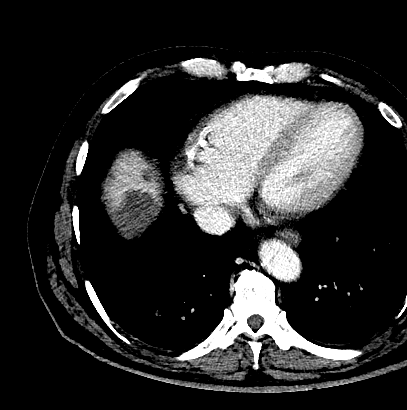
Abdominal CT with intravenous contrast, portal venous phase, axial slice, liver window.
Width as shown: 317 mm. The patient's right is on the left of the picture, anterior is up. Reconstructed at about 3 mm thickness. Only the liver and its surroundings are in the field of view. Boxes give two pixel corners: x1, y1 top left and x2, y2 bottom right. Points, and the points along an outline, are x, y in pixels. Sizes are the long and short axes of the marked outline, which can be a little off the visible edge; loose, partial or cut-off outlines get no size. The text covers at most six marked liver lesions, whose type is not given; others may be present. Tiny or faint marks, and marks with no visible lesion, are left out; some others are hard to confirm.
Two focal liver lesions are marked on this slice. (1) Round poorly enhancing, hypoattenuating lesion, in the right hepatic lobe, at (138, 210). It is larger on the slices below. (2) Round hypoattenuating, poorly enhancing focal lesion, 10 x 9 mm, in the right lobe, within x1=142 y1=170 x2=153 y2=180. Lesion 1's attenuation is about 40 HU; the adjacent liver is about 90 HU.